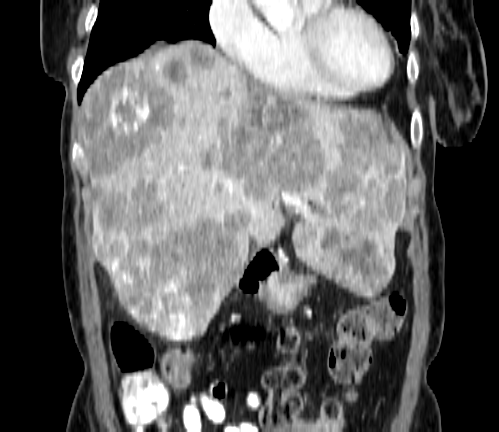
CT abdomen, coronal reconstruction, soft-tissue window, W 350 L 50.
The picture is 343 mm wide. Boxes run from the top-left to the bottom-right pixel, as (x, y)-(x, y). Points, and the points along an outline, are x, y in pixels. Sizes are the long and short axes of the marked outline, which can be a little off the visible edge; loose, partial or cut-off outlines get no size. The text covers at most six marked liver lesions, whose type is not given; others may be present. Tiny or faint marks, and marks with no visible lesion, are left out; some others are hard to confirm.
Findings: This plane shows at least five marked areas, which belong to at least two liver lesions. (1a) Large hypoattenuating part, in the left hepatic lobe, at (273, 146). (1b) Large heterogeneous part in the liver, subcapsular, at (171, 277). (1c) Lobulated hypoattenuating part, 118 x 60 mm overall, in the liver, abutting the liver capsule, outline (193, 44) (208, 48) (214, 64) (211, 69) (189, 69) (181, 86) (169, 87) (173, 121) (162, 131) (159, 143) (145, 147) (134, 160) (125, 160) (114, 174) (91, 174) (84, 152) (83, 122) (88, 92) (101, 74) (113, 70) (114, 65) (151, 65) (164, 83) (162, 65). (1d) 13 x 10 mm hypoattenuating part in the left lobe, within (202, 153)-(215, 169). (2) Hypoattenuating lesion in the left hepatic lobe, at (225, 93). Part 1a measures about 95 HU against about 145 HU in the liver around it. It is heterogeneous, ranging from about 55 to 130 HU. Its outline is notched, as when neighboring lesions touch.
Summary: Multiple liver lesions.